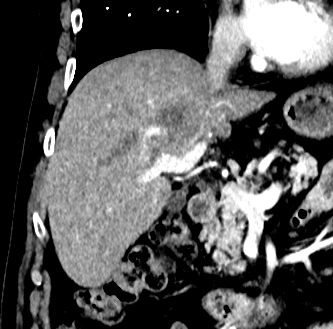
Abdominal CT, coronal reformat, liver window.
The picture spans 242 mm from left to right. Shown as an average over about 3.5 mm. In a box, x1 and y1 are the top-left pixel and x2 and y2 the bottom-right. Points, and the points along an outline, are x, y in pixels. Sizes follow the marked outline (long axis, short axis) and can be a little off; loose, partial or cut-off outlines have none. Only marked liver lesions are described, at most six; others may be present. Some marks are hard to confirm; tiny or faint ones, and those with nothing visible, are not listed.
Findings: There is a lobulated hypoattenuating lesion in the liver. It is hypoattenuating to the liver parenchyma by about 25 HU (50 versus 75 HU). It could be a cluster of lesions or two adjacent lesions that have merged. Location on the image: (179, 123).
Conclusion: Lobulated hypoattenuating lesion in the liver.